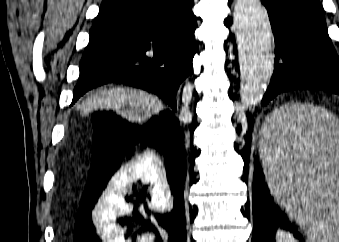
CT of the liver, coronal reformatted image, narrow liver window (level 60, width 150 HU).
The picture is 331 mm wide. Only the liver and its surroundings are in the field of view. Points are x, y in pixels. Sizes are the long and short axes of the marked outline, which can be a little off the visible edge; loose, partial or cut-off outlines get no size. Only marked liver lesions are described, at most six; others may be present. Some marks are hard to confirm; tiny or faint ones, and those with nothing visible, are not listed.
Findings: An oval mildly hypoattenuating lesion is seen in the liver; it measures about 26 by 19 mm on this plane. It is hypoattenuating to the liver parenchyma by about 15 HU (60 versus 75 HU). Position: (139, 110).
Impression: Oval mildly hypoattenuating lesion in the liver, up to 2.6 cm here.